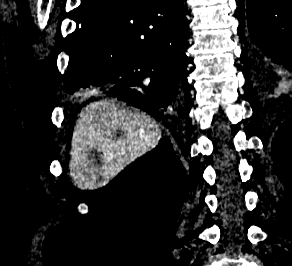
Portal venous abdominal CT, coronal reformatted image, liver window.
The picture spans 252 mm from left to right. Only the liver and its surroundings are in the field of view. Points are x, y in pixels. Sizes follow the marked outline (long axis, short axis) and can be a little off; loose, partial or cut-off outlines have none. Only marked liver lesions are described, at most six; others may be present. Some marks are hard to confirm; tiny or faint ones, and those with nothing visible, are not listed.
FINDINGS: This plane shows three marked liver lesions. (1) Hypoattenuating mass, in the right liver lobe, at (93, 165). (2) 12 x 11 mm rounded hypoattenuating, poorly enhancing lesion in the right hepatic lobe, at (118, 134). (3) Hypoattenuating lesion, in the right lobe, subcapsular, at (119, 105). This plane passes near its edge. Lesion 1 is hypoattenuating to the liver parenchyma by about 30 HU (75 versus 105 HU). It shows heterogeneous contrast enhancement, from about 40 to 100 HU.
Impression: Three liver lesions in the right lobe on this plane. All are hypoattenuating to the liver.